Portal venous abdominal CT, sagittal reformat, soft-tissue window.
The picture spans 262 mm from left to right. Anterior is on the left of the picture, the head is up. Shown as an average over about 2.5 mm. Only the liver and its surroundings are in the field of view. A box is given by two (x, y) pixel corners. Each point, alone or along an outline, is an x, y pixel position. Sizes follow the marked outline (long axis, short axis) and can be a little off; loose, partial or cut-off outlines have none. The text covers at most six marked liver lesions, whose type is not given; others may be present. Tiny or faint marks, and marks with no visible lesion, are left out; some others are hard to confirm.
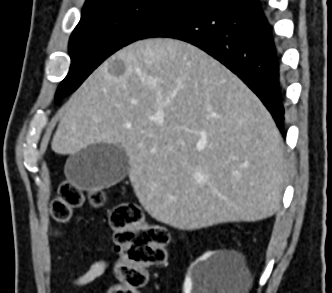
On this image: Round hypoattenuating, poorly enhancing lesion in the right hepatic lobe, about 1.5 x 1.4 cm. It measures about 45 HU against about 95 HU in the liver around it. Its edge follows (115, 58) (118, 58) (119, 60) (123, 61) (125, 65) (124, 73) (118, 76) (110, 74) (108, 70) (109, 62) (114, 60).
Impression: Round hypoattenuating, poorly enhancing lesion in the right hepatic lobe, 1.5 cm on this plane.